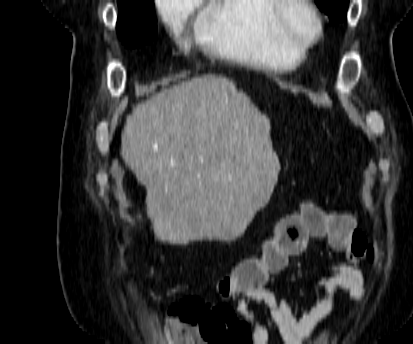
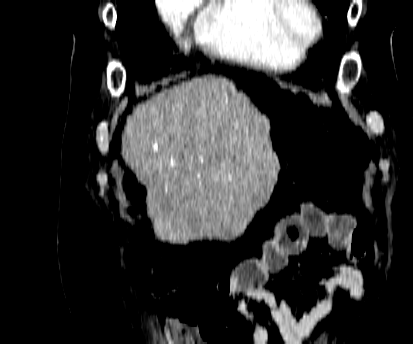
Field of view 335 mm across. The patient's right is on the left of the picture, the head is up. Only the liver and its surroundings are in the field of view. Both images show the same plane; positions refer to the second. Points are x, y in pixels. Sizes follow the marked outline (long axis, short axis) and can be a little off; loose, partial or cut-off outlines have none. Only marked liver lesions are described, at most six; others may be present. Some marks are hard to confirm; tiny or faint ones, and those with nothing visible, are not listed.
Portal venous liver CT, coronal reformat, shown in an abdominal window and a narrow liver window.
This plane shows a hypoattenuating lesion in the liver, about 1.3 x 1.1 cm. It is hypoattenuating to the liver parenchyma by about 20 HU (55 versus 75 HU). Position: (166, 205).